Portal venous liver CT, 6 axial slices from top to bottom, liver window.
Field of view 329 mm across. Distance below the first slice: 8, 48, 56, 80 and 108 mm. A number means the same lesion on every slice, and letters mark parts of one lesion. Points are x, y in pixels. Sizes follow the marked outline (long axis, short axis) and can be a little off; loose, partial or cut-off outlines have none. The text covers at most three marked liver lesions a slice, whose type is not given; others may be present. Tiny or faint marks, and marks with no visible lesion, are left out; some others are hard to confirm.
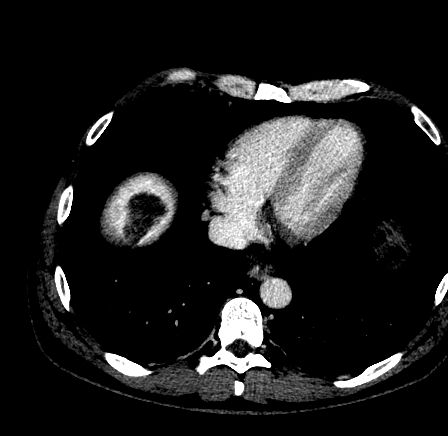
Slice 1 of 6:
(1) Ovoid hypoattenuating mass mostly in the right hepatic lobe. It is larger on the slices below. Its attenuation is about 35 HU; the adjacent liver is about 130 HU. It is well defined. Position: (144, 210).
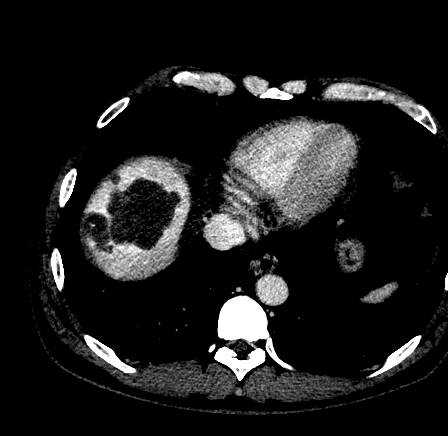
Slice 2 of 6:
This slice shows two marked areas that join into one lesion outside it. (1a) Large hypoattenuating part mainly in the right lobe, at (138, 215). It is larger on the slices below. (1b) Hypoattenuating part in the right liver lobe, at (115, 179). This slice passes near its upper end. Part 1a is hypoattenuating to the liver parenchyma by about 95 HU (35 versus 130 HU). Its margin is well defined.
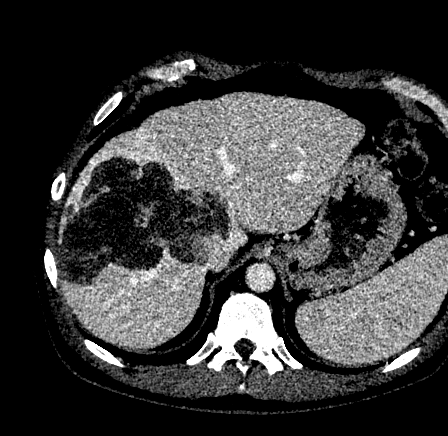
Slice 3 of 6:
(1) There is a hypoattenuating lesion mostly in the right hepatic lobe, measuring about 132 x 86 mm overall. It is hypoattenuating to the liver parenchyma by about 80 HU (40 versus 120 HU). It is partially enhancing.
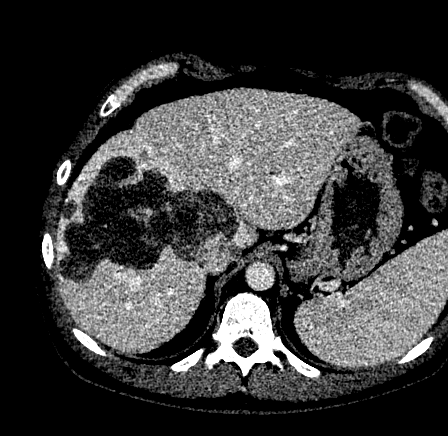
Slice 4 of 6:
(1) Lobulated hypoattenuating mass lesion mainly in the right lobe, about 136 x 85 mm overall. It is hypoattenuating to the liver parenchyma by about 75 HU (40 versus 115 HU). It is partially enhancing.
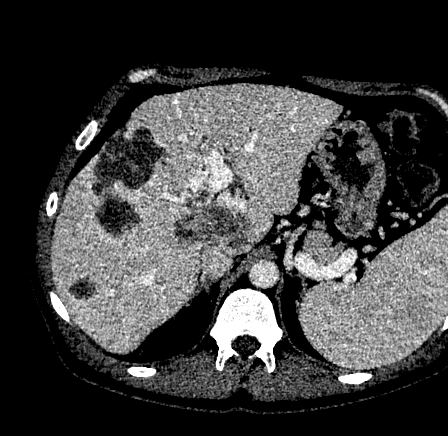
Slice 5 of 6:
This slice shows three marked areas, which belong to two liver lesions. (1a) Poorly enhancing, hypoattenuating part mostly in the right hepatic lobe, 81 x 43 mm overall, at (129, 162). (1b) Lobulated hypoattenuating part, in the liver, at (211, 223). (2) Ovoid poorly enhancing, hypoattenuating focal lesion in the right hepatic lobe, posteriorly, at (82, 289). It is larger on the slices below. Part 1a is hypoattenuating to the liver parenchyma by about 70 HU (45 versus 115 HU). It may consist of adjoining lesions.
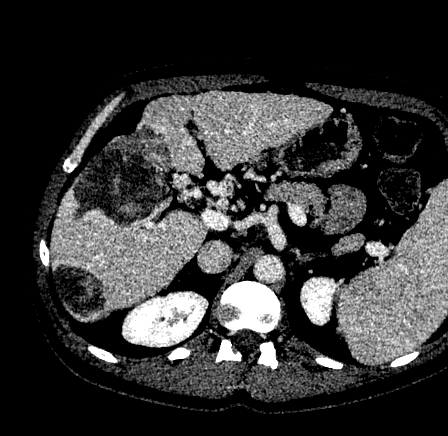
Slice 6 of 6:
Two focal liver lesions are marked on this slice. (1) Hypoattenuating mass lesion, 85 x 61 mm, mostly in the right hepatic lobe, abutting the liver capsule, at (126, 180). (2) Poorly enhancing, hypoattenuating mass lesion, 46 x 31 mm, in the right hepatic lobe, toward the back, abutting the liver capsule, at (78, 290). Lesion 1 measures about 50 HU against about 115 HU in the liver around it. It is partially enhancing, ranging from about 25 to 90 HU.
IMPRESSION: Marked liver lesions in the right lobe; areas that are separate on one slice join above or below it.